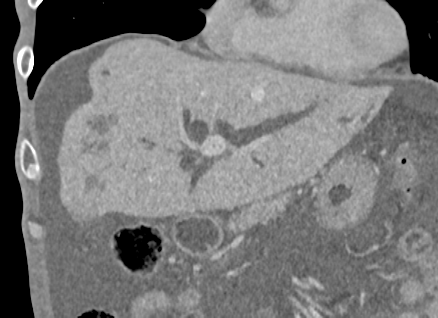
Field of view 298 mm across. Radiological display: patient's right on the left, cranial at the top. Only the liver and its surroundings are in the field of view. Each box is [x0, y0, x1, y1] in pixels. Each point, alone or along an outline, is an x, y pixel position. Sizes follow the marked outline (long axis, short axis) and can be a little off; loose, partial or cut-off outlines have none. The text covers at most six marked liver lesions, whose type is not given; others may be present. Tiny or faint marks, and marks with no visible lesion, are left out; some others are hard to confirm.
Abdominal CT, portal venous phase, coronal reconstruction, soft-tissue window.
{"findings": "Two marked liver lesions are seen on this plane. (1) Lobulated hypoattenuating lesion, in the right lobe, at (100, 126). Only its margin lies in this plane. (2) 14 x 11 mm ovoid poorly enhancing, hypoattenuating lesion in the right lobe, within [85, 175, 104, 189].", "appearance": "Lesion 1 is hypoattenuating to the liver parenchyma by about 45 HU (55 versus 100 HU). It is partially enhancing, ranging from about 30 to 90 HU. It could be a cluster of lesions or two adjacent lesions that have merged.", "impression": "Two liver lesions in the right lobe on this plane."}